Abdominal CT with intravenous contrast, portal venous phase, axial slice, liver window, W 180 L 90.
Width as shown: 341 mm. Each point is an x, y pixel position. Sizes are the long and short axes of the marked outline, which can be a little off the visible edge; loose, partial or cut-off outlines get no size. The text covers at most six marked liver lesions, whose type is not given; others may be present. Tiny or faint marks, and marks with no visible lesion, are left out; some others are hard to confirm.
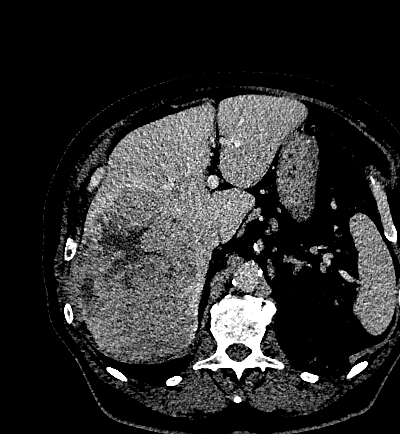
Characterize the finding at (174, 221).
Hypoattenuating lesion in the liver.
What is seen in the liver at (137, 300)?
Large hypoattenuating mass mainly in the right lobe, subcapsular. It measures about 70 HU against about 95 HU in the liver around it.